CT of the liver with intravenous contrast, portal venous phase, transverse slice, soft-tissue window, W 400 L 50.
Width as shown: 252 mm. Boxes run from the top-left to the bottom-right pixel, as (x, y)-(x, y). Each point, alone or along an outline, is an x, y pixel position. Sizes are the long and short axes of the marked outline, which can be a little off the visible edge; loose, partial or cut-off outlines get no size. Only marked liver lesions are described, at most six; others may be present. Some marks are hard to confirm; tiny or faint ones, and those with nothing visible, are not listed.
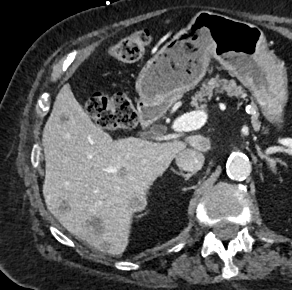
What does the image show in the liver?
Six marked liver lesions are seen on this slice. (1) Poorly enhancing, hypoattenuating lesion in the right liver lobe, posteriorly, at (94, 227). (2) Rounded hypoattenuating, poorly enhancing lesion, 11 by 11 mm, in the right liver lobe, toward the back, within (58, 200)-(70, 212). (3) 12 by 10 mm round hypoattenuating focal lesion in the right lobe, posteriorly, within (130, 197)-(142, 207). (4) Poorly enhancing, hypoattenuating focal lesion, 10 by 9 mm, in the right hepatic lobe, posteriorly, within (100, 241)-(111, 251). (5) 9 mm hypoattenuating lesion in the right lobe, within (60, 114)-(69, 122). (6) Hypoattenuating lesion, 7 mm, in the right lobe, within (119, 168)-(125, 175). At this size, lesion 6 is too small to characterize.
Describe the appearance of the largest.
Lesion 1 measures about 60 HU against about 110 HU in the liver around it.